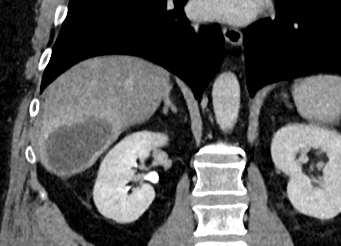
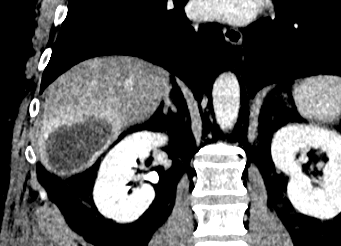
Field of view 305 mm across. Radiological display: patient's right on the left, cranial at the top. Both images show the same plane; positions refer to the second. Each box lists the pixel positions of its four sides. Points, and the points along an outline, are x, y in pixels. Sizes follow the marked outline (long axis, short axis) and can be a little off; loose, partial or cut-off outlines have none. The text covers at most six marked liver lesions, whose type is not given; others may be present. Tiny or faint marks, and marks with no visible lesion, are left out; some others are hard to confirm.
CT abdomen, coronal reformatted image, soft-tissue window, then liver window.
Findings: An oval hypoattenuating focal lesion is seen in the right liver lobe; it measures about 6.5 x 4.3 cm on this plane. It measures about 20 HU against about 80 HU in the liver around it. Its bounding box is left=45, top=115, right=112, bottom=172.
Conclusion: Oval hypoattenuating focal lesion in the right liver lobe, 6.5 cm on this plane.